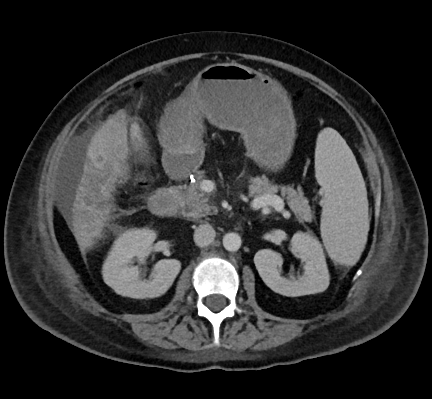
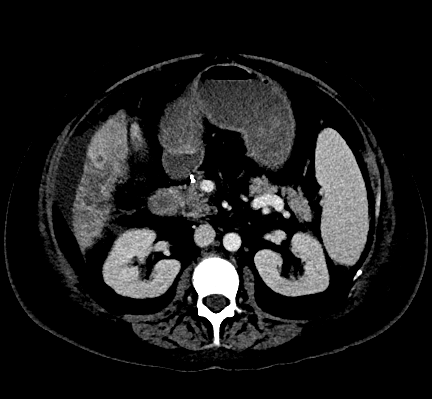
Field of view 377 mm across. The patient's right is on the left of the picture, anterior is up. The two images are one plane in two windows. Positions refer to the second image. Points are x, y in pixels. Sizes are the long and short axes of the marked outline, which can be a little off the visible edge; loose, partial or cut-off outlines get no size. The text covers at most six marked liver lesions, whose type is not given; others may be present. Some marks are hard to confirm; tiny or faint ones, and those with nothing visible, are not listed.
Portal venous CT of the liver, axial image, soft-tissue window, then liver window.
- Findings: A large faintly hypoattenuating lesion is seen in the right lobe. It is larger on the slices above.
- Appearance: It is hypoattenuating to the liver parenchyma by about 15 HU (50 versus 65 HU).
- Position: (96, 187).
- Impression: Large faintly hypoattenuating lesion in the right lobe on this slice.